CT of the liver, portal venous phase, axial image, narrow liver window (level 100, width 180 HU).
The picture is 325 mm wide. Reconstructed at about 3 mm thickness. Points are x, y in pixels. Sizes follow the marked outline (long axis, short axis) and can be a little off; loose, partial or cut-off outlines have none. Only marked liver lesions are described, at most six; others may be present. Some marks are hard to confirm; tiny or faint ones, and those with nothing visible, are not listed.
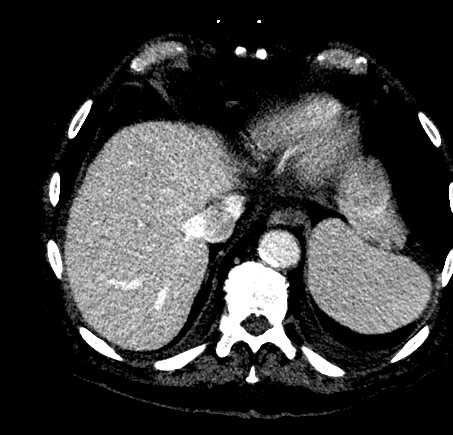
FINDINGS: There is a hypoattenuating mass in the left liver lobe. It is larger on the slices below. Its attenuation is about 100 HU; the adjacent liver is about 125 HU. It shows heterogeneous contrast enhancement, from about 45 to 125 HU. Location on the image: (369, 181).
Summary: Hypoattenuating mass in the left liver lobe on this slice.